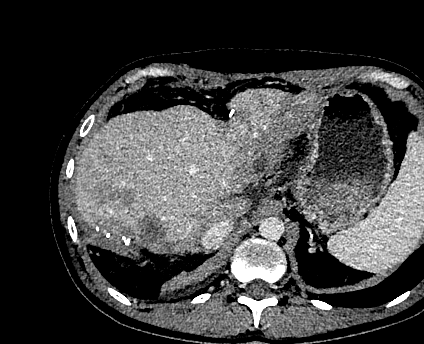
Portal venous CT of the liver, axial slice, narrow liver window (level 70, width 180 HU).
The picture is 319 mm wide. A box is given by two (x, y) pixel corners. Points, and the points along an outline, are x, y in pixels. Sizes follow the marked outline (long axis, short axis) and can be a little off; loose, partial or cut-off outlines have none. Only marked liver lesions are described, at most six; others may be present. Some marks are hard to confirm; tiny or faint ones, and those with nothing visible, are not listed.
FINDINGS: There are at least three marked areas on this slice; they are parts of at least two liver lesions. (1a) 23 by 22 mm round poorly enhancing, hypoattenuating part in the right liver lobe, posteriorly, outline (146, 215) (155, 217) (159, 221) (164, 231) (162, 238) (157, 242) (145, 243) (133, 233) (137, 227) (139, 220). (1b) Slightly hypoattenuating part in the right liver lobe, at (101, 194). (2) Round hypoattenuating focal lesion, 14 by 13 mm, in the liver, outline (259, 157) (266, 158) (269, 163) (268, 171) (263, 174) (256, 173) (252, 168) (253, 162). Part 1a measures about 55 HU against about 85 HU in the liver around it.
Conclusion: Multiple liver lesions. All are hypoattenuating to the liver.